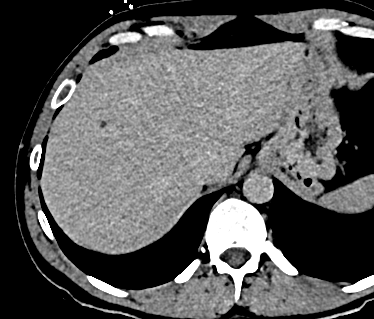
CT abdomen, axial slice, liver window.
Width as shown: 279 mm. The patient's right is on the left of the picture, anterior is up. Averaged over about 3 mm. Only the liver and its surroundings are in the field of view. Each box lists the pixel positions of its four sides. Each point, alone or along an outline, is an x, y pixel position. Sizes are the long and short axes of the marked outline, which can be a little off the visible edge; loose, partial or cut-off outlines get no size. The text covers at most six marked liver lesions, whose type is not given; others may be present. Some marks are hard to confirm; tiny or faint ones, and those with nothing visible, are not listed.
On this image: Hypoattenuating focal lesion in the right hepatic lobe, about 6 mm. It is too small to characterize. Its bounding box is left=100, top=120, right=106, bottom=128.
Impression: Hypoattenuating focal lesion in the right hepatic lobe, 6 mm on this slice.